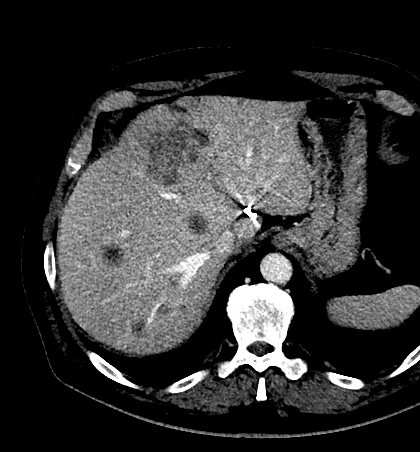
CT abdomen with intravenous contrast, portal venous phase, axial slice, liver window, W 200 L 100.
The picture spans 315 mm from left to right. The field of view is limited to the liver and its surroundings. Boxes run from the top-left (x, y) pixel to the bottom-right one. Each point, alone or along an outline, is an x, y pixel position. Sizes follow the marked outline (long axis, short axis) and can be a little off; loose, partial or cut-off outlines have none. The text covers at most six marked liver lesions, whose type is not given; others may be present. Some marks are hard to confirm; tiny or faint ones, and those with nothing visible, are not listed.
Description: This slice shows at least five marked liver lesions. (1) Hypoattenuating lesion in the liver, at (170, 145). (2) 1.9 x 1.7 cm rounded poorly enhancing, hypoattenuating lesion in the right liver lobe, outline 109,245 115,245 119,247 123,252 122,261 117,266 108,265 103,261 102,248. (3) 1.7 x 1.4 cm round hypoattenuating focal lesion in the liver, outline 193,214 199,214 206,219 207,228 204,232 195,233 190,229 188,225 188,218. (4) Hypoattenuating lesion, 1.2 x 1.1 cm, in the right liver lobe, posteriorly, outline 139,321 142,321 145,324 145,331 142,335 137,335 132,331 132,325. (5) Hypoattenuating focal lesion in the right hepatic lobe, at (173, 283). This slice passes near its lower end. Lesion 1's attenuation is about 75 HU; the adjacent liver is about 105 HU.
Conclusion: Multiple liver lesions. All are hypoattenuating to the liver.